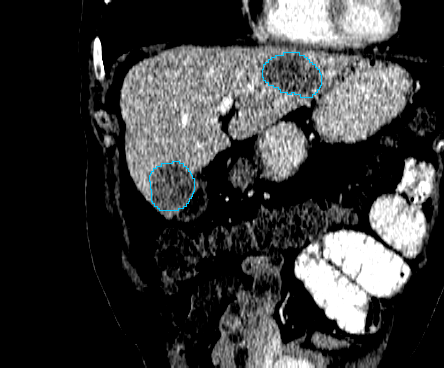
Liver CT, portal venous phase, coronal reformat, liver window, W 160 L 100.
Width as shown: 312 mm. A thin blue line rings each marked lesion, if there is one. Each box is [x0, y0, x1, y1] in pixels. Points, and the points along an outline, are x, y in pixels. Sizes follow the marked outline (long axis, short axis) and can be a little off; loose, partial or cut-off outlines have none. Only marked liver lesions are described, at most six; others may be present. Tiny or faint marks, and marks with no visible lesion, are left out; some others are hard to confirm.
- Findings: Two marked liver lesions are seen on this plane. (1) Hypoattenuating lesion, 4.2 x 2.9 cm, in the left liver lobe, at (291, 73). (2) 3.6 x 3.2 cm hypoattenuating lesion in the liver, at (172, 185).
- Appearance: Lesion 1 measures about 70 HU against about 110 HU in the liver around it.
- Impression: Two liver lesions, the largest 4.2 cm on this plane.